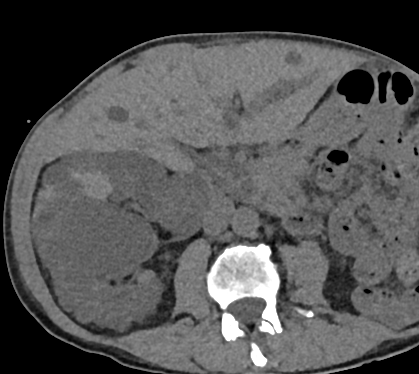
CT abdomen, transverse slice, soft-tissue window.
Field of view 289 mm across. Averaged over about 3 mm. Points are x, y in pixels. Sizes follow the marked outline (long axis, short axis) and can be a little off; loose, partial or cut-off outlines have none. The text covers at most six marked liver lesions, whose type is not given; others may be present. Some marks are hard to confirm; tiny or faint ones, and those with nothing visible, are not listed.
This slice shows at least two marked liver lesions. (1) 15 by 11 mm ovoid hypoattenuating lesion in the right hepatic lobe, at (117, 114). (2) Hypoattenuating focal lesion, 12 by 10 mm, in the left lobe, at (294, 58). Lesion 1's attenuation is about 10 HU; the adjacent liver is about 60 HU.